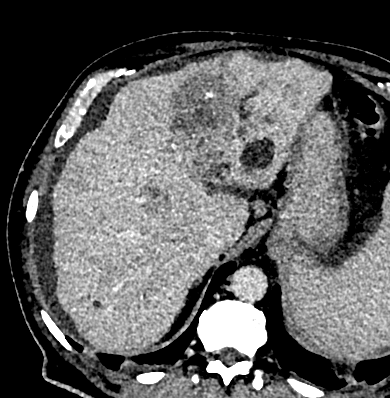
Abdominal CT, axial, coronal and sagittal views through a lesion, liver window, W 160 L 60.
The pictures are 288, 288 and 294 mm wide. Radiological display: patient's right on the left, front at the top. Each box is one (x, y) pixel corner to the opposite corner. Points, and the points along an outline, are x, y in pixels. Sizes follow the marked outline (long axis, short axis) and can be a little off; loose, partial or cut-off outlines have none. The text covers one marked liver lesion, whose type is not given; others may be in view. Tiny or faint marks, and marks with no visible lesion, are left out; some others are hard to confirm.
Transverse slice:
This slice shows a hypoattenuating lesion in the left hepatic lobe, about 27 by 22 mm. It is hypoattenuating to the liver parenchyma by about 70 HU (10 versus 80 HU). It is well circumscribed. Location on the image: (241, 139) to (273, 168).
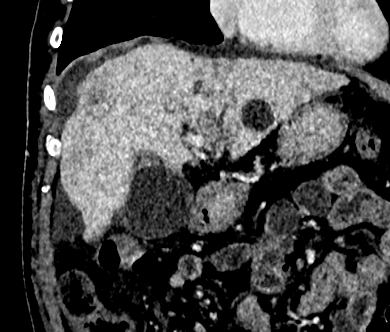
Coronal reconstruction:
25 by 23 mm. Position: (242, 99) to (273, 130).
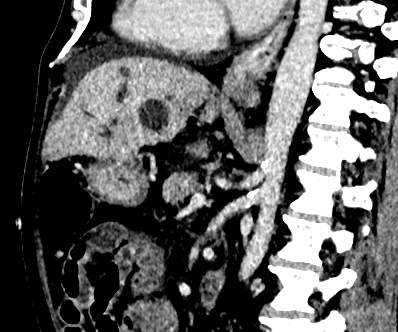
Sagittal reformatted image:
25 by 22 mm. Location on the image: (140, 99) to (168, 130).
Conclusion: The lesion has a longest axial diameter of 27 mm over all slices, spans 24 mm from top to bottom and holds about 7 mL.